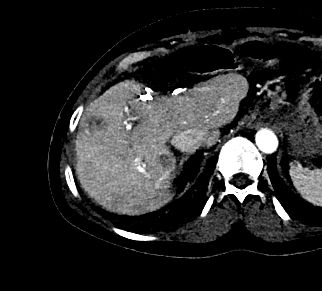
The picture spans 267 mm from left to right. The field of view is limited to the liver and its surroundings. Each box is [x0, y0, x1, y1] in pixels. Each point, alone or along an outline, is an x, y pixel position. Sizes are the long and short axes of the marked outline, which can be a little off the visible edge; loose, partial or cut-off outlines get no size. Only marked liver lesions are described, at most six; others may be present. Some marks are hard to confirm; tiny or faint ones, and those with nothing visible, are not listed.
Liver CT, axial slice, liver window, W 150 L 100.
- Findings: Two focal liver lesions are marked on this slice. (1) Ovoid hypoattenuating lesion, 1.8 x 1.3 cm, in the right hepatic lobe, outline 90,115 96,115 101,117 105,123 104,127 101,129 90,129 85,122 86,118. (2) Round hypoattenuating lesion, 1.1 x 1.0 cm, in the right liver lobe, outline 161,155 169,156 170,158 169,165 163,166 161,164 159,159.
- Appearance: Lesion 1 is hypoattenuating to the liver parenchyma by about 25 HU (80 versus 105 HU).
- Impression: Multiple liver lesions in the right lobe, up to 1.8 cm here.